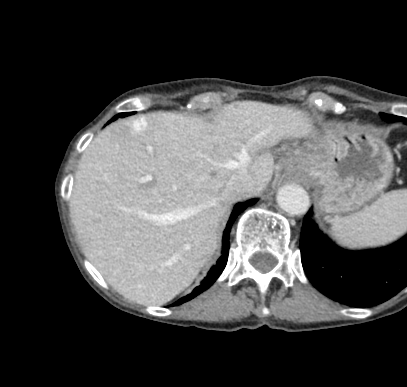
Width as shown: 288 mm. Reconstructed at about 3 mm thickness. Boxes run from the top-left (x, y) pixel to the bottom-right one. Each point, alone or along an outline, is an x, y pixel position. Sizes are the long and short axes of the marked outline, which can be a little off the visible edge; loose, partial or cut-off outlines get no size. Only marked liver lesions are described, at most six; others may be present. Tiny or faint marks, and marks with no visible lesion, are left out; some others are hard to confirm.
Portal venous CT of the liver, axial slice, soft-tissue window, W 400 L 40.
- Findings: This slice shows two marked liver lesions. (1) Round hyperattenuating focal lesion, 1.6 x 1.4 cm, in the right liver lobe, anteriorly, subcapsular, within (129, 117) to (148, 134). (2) 0.4 cm hypoattenuating lesion in the liver, within (211, 172) to (215, 176). At this size, lesion 2 is too small to characterize.
- Appearance: Lesion 1 is hyperattenuating to the liver parenchyma by about 60 HU (180 versus 120 HU).
- Impression: Two liver lesions, the largest 1.6 cm on this slice.